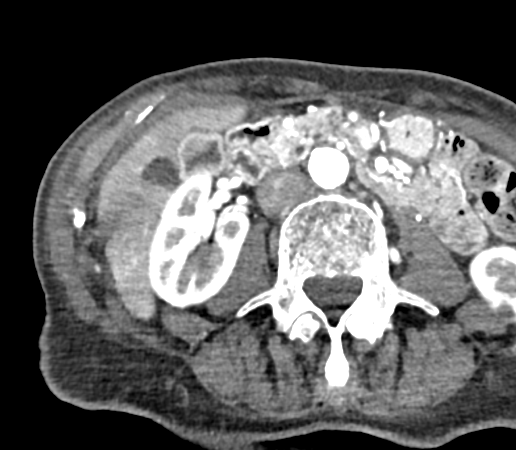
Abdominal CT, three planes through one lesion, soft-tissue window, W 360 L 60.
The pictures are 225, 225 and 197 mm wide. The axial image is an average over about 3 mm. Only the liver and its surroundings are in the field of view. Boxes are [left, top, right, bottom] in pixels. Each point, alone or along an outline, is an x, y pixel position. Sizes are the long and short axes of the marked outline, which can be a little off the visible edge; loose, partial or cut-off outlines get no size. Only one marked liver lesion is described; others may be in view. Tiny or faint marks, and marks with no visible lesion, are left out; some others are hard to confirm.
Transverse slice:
There is a hypoattenuating lesion in the right liver lobe, measuring about 16 by 13 mm. Its attenuation is about 25 HU; the adjacent liver is about 125 HU. It is well defined. Its bounding box is [143, 158, 177, 185].
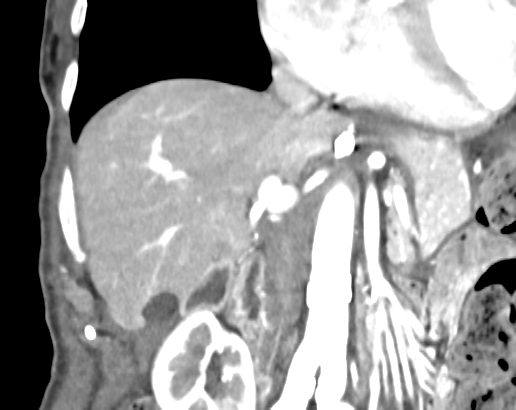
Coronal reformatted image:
17 by 14 mm. Location on the image: [143, 291, 178, 324].
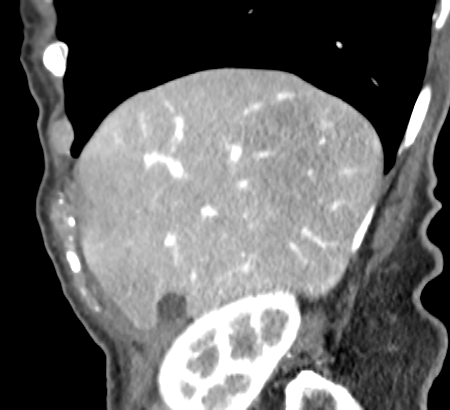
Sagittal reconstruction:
16 by 13 mm. Position: [158, 291, 185, 324].
Summary: The lesion spans 16 mm transverse, 12 mm anteroposterior and 15 mm craniocaudal, volume about 1.5 mL.